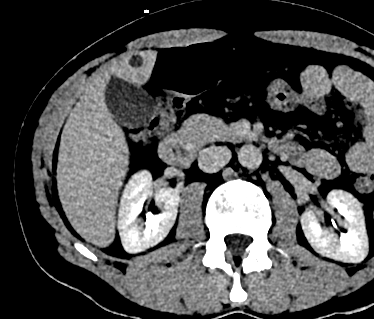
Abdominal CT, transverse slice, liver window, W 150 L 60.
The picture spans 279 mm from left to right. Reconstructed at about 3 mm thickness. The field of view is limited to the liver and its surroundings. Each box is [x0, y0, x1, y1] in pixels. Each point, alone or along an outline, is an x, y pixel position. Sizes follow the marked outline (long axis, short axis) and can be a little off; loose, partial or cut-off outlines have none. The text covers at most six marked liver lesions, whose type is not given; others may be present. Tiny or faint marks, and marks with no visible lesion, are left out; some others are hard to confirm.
FINDINGS: This slice shows a round hypoattenuating lesion in the liver, about 11 x 9 mm. Its attenuation is about 15 HU; the adjacent liver is about 70 HU. It is well circumscribed. Outline: 133,55 139,55 142,58 142,64 140,66 132,66 129,63 129,60.
IMPRESSION: Round hypoattenuating lesion, 1.1 cm, in the liver.